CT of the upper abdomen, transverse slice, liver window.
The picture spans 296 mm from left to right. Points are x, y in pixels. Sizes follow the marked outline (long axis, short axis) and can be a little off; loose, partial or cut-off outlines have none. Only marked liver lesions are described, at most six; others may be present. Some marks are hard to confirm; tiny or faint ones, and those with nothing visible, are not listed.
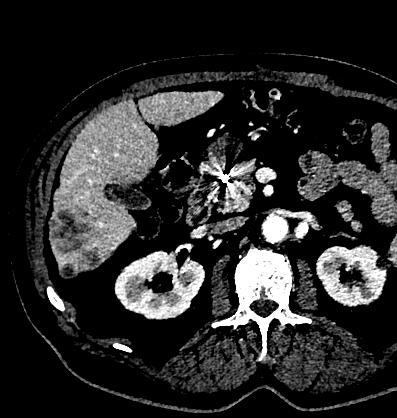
Description: This slice shows three marked areas that join into one lesion outside it. (1a) Lobulated hypoattenuating part in the right hepatic lobe, at (67, 227). This slice passes near its lower end. (1b) Hypoattenuating part, in the right hepatic lobe, at (92, 258). This slice passes near its lower end. (1c) Rounded hypoattenuating part in the right lobe, toward the back, at (68, 270). This slice passes near its lower end. Part 1a measures about 60 HU against about 100 HU in the liver around it. It may consist of adjoining lesions.